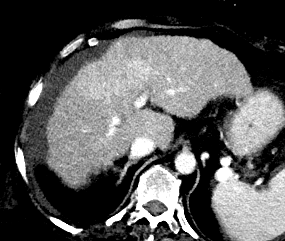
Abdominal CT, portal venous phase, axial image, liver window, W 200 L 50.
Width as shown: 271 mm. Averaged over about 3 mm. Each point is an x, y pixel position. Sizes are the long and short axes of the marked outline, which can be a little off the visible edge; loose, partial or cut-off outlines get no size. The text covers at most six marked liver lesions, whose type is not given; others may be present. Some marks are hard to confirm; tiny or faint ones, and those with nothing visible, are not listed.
This slice shows a large faintly hyperattenuating lesion in the liver. It is hyperattenuating to the liver parenchyma by about 15 HU (95 versus 80 HU). Position: (102, 79).